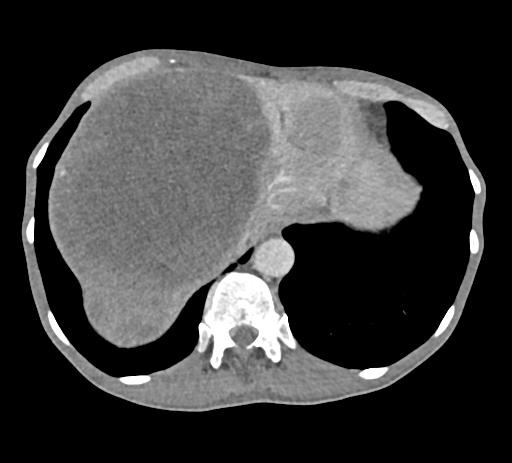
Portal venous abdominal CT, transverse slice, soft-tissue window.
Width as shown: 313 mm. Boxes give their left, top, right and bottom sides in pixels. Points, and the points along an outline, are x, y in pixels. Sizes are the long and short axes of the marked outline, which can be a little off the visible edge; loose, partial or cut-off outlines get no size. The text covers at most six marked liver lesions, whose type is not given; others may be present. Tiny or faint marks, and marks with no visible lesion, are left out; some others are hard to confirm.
FINDINGS: This slice shows three marked areas, which belong to two liver lesions. (1) 17.7 x 12.0 cm oval hypoattenuating lesion in the liver, abutting the liver capsule, within left=57, top=67, right=282, bottom=341. (2a) Hypoattenuating part in the left lobe, at (316, 133). (2b) Hypoattenuating part, 1.1 x 0.8 cm, in the left hepatic lobe, within left=335, top=179, right=350, bottom=194. Lesion 1 measures about 40 HU against about 110 HU in the liver around it. It enhances only in part, measuring from about 20 to 70 HU.
Summary: Multiple liver lesions in both lobes, up to 17.7 cm here. All are hypoattenuating to the liver.